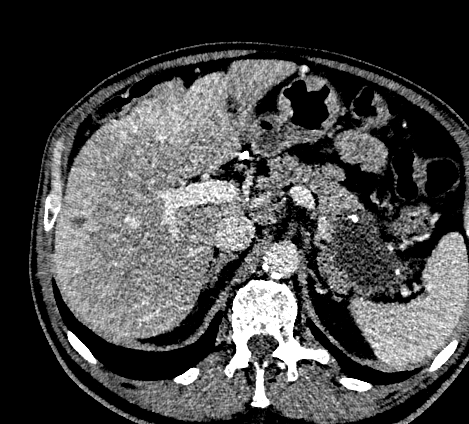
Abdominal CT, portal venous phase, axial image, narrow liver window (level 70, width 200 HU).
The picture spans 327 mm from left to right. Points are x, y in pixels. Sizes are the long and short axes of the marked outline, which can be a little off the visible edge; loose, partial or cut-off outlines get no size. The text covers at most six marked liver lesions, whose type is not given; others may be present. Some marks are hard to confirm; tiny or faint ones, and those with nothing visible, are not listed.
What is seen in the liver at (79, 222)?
Hypoattenuating lesion in the right liver lobe, about 9 by 6 mm.
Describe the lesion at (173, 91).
Mildly hypoattenuating lesion in the liver. This slice passes near its lower end. Its attenuation is about 85 HU; the adjacent liver is about 100 HU.